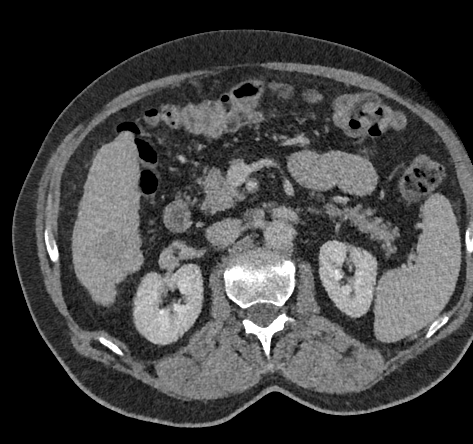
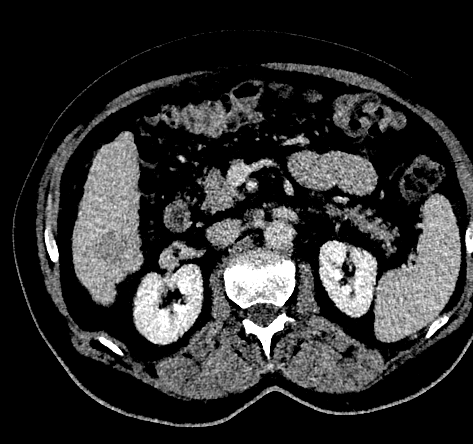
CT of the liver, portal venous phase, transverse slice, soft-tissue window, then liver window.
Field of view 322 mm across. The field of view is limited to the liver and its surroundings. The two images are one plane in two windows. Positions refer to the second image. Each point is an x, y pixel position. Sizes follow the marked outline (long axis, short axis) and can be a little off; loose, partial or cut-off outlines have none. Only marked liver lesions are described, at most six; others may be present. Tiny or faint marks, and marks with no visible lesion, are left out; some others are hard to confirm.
Round hypoattenuating lesion in the right liver lobe, about 2.4 x 2.2 cm. Its attenuation is about 65 HU; the adjacent liver is about 85 HU.